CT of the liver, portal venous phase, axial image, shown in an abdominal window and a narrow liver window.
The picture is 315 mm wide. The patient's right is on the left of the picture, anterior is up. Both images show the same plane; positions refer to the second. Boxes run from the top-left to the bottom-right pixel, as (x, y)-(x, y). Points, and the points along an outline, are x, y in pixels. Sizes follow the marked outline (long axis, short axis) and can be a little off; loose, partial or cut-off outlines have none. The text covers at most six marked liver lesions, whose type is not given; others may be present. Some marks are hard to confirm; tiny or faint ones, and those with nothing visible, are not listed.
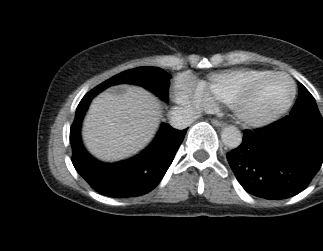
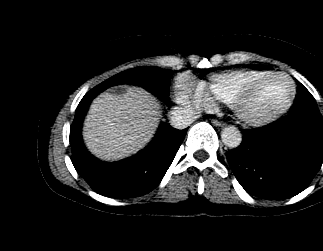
{"findings": "Hypoattenuating, poorly enhancing focal lesion in the right lobe, toward the front.", "appearance": "It measures about 40 HU against about 100 HU in the liver around it.", "position": "It lies at (121, 89).", "impression": "Hypoattenuating, poorly enhancing focal lesion in the right lobe on this slice."}